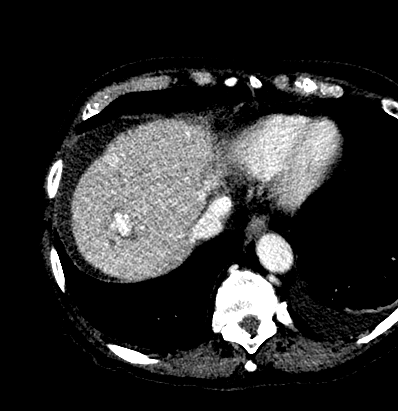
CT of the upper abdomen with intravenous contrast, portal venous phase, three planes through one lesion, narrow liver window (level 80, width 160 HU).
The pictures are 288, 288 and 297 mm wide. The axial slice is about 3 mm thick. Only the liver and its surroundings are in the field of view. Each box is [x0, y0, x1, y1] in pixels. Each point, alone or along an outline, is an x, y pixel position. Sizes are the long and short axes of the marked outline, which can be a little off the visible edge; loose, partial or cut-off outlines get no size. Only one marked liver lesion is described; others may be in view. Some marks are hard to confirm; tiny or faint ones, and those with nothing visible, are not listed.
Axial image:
Focal lesion with heterogeneous enhancement in the right hepatic lobe. It lies at (119, 227).
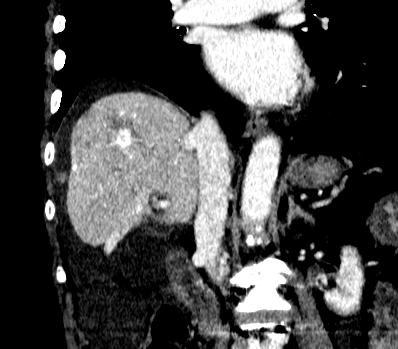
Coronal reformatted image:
Location on the image: (120, 132).
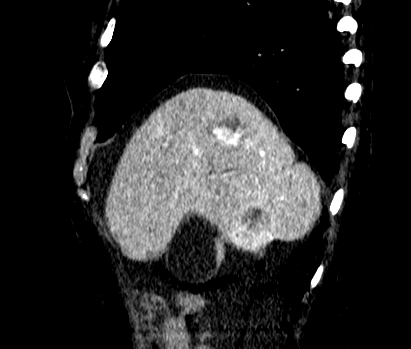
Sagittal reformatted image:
24 x 23 mm. Its edge follows 227,116 236,116 239,119 242,127 242,137 234,146 224,146 223,144 219,143 211,133 212,123 215,120 226,118.
Summary: Focal lesion with heterogeneous enhancement in the right hepatic lobe.